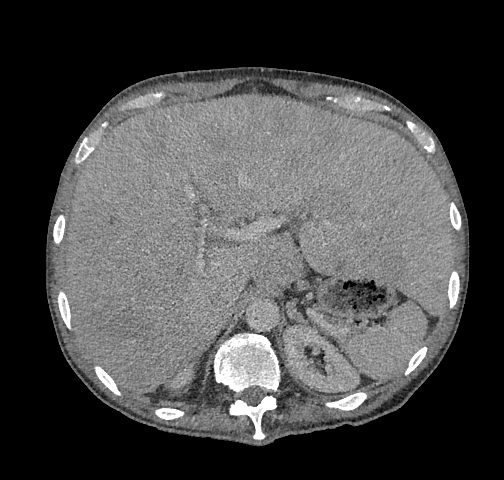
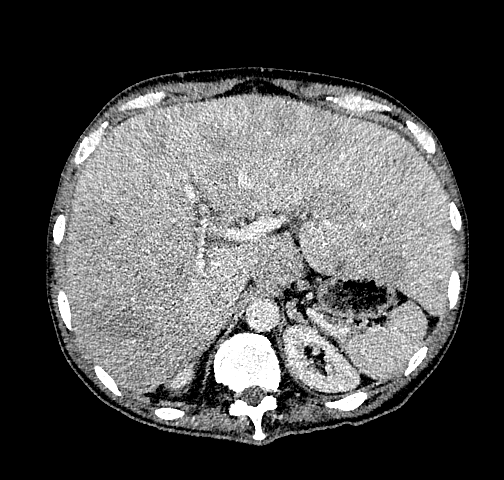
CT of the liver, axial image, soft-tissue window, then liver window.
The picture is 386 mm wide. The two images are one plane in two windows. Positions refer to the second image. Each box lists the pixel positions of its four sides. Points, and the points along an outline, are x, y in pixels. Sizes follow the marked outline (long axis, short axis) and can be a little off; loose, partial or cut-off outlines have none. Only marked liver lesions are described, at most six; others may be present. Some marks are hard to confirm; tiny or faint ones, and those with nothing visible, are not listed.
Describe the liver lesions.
This slice shows at least nine marked liver lesions. (1) Mildly hypoattenuating mass in the left liver lobe, at (329, 203). (2) Slightly hypoattenuating lesion in the right hepatic lobe, toward the back, at (113, 323). It is larger on the slices above. (3) 3.0 x 2.5 cm rounded slightly hypoattenuating lesion in the left hepatic lobe, within left=267, top=102, right=301, bottom=135. (4) Lobulated mildly hypoattenuating mass, in the liver, at (158, 128). (5) Mildly hypoattenuating lesion, 1.8 x 1.4 cm, in the left lobe, within left=209, top=131, right=229, bottom=151. (6) 1.2 x 1.1 cm rounded hypoattenuating lesion in the left liver lobe, within left=333, top=260, right=346, bottom=275.
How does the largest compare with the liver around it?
Lesion 1 is hypoattenuating to the liver parenchyma by about 15 HU (65 versus 80 HU).